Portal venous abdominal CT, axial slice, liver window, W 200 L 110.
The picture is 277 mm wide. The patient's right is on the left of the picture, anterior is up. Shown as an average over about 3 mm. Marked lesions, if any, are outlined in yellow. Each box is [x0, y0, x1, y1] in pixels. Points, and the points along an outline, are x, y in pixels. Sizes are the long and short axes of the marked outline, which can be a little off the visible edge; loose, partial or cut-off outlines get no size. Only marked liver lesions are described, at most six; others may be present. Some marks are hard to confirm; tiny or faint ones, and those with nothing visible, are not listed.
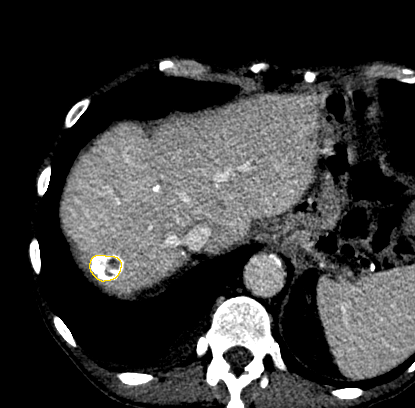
This slice shows a hyperattenuating focal lesion in the right lobe, toward the back, about 21 x 17 mm. Its attenuation is about 205 HU; the adjacent liver is about 120 HU. A markedly hyperattenuating focus of over 300 HU lies within it at (96, 267).